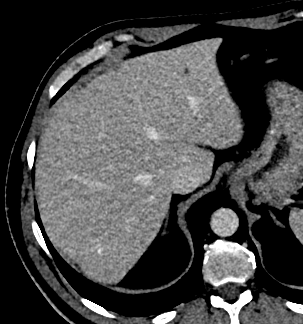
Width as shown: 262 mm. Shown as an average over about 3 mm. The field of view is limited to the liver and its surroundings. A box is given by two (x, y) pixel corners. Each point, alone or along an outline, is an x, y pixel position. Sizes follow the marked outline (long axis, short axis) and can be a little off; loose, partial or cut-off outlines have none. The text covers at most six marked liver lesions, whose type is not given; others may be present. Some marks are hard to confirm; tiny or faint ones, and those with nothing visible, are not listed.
CT of the liver with intravenous contrast, portal venous phase, axial slice, liver window, W 200 L 90.
Description: Hypoattenuating focal lesion in the left lobe, about 6 mm. It is too small to characterize. Location on the image: (184, 68)-(188, 73).
Summary: Hypoattenuating focal lesion in the left lobe, up to 6 mm here.